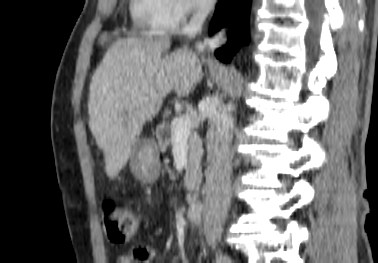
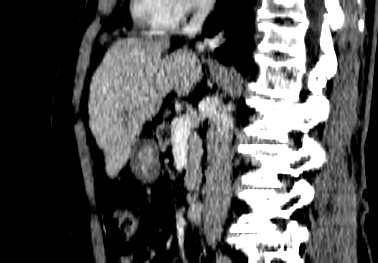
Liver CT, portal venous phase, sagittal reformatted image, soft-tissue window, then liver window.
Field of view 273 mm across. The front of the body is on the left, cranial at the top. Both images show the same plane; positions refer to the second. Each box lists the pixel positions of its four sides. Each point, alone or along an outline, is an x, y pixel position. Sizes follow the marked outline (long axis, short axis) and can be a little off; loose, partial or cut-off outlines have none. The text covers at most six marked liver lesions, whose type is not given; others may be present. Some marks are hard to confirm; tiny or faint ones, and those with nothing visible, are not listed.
{"findings": "There is a hypoattenuating focal lesion in the left liver lobe, measuring about 10 x 7 mm.", "appearance": "Its attenuation is about 70 HU; the adjacent liver is about 95 HU.", "position": "It lies within left=121, top=111, right=130, bottom=124.", "impression": "Hypoattenuating focal lesion in the left liver lobe, up to 1.0 cm here."}